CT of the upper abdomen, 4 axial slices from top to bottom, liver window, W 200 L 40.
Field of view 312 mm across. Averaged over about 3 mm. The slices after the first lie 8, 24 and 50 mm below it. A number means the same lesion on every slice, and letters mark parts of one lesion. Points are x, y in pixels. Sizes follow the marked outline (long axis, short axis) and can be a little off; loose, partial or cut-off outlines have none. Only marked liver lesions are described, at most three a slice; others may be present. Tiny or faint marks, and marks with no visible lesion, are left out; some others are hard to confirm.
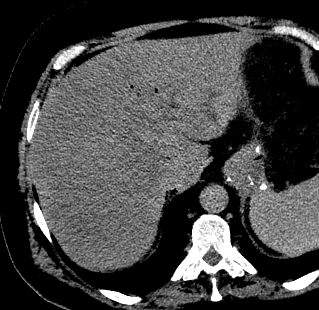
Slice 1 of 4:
(1) There is a lesion in the left hepatic lobe. This slice passes near its upper end. Location on the image: (210, 114).
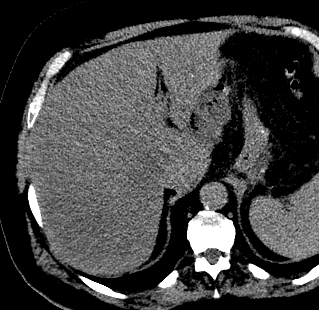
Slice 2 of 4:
(1) An oval lesion is seen in the left hepatic lobe; it measures about 53 by 35 mm on this slice. It is heterogeneous, ranging from about -40 to 30 HU. Location on the image: (211, 113).
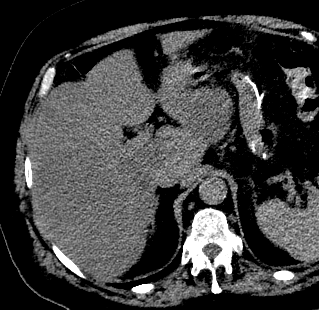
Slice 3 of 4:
(1) This slice shows an oval focal lesion in the left lobe, about 56 by 41 mm. Position: (211, 115).
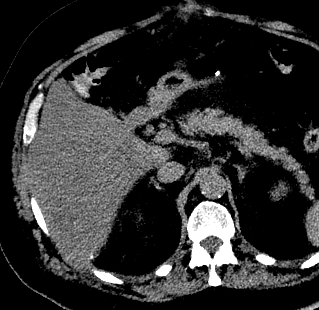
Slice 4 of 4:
No marked lesion here.
Conclusion: One marked liver lesion is seen on these slices in the left lobe.